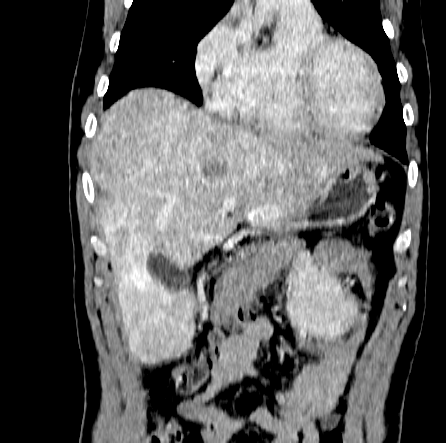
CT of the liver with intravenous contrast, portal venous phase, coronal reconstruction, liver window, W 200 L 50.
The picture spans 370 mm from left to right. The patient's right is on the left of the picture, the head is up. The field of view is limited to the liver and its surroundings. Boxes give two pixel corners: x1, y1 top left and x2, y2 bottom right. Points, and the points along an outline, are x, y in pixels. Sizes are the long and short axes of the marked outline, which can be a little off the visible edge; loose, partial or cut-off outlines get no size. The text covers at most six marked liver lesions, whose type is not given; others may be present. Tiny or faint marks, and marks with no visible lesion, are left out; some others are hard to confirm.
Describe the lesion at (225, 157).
Large lesion mainly in the left lobe.
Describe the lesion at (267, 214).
Hyperattenuating lesion in the left hepatic lobe. It measures about 115 HU against about 80 HU in the liver around it.